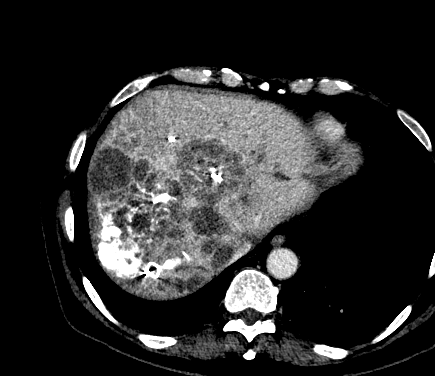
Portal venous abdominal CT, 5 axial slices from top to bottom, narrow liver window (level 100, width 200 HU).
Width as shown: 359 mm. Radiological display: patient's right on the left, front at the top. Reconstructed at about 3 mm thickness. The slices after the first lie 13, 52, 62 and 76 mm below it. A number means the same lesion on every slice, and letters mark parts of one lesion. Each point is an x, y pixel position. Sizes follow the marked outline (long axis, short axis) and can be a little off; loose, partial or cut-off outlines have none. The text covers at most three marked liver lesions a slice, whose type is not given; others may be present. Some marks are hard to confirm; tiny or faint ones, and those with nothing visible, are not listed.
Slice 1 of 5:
(1) A large heterogeneous mass lesion is seen in the liver. A markedly hyperattenuating focus of over 300 HU lies within it. Location on the image: (158, 235).
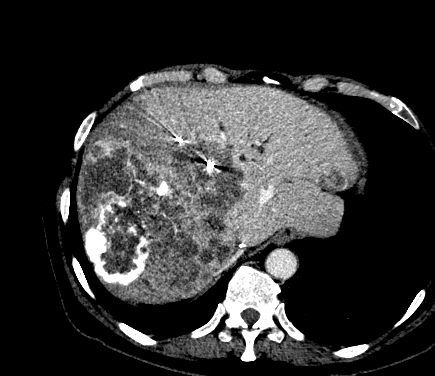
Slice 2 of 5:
Two focal liver lesions are marked on this slice. (1) Large lobulated heterogeneous lesion in the liver, abutting the liver capsule, at (163, 248). (2) Hypoattenuating lesion, 2.1 x 1.8 cm, in the left lobe, at (332, 181). Lesion 1's outline is notched, as when neighboring lesions touch. A markedly hyperattenuating focus of over 300 HU lies within it.
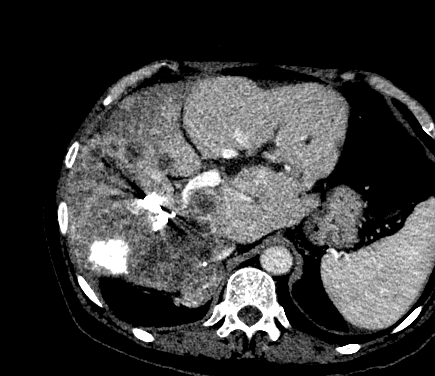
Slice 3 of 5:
This slice shows at least four marked areas, which belong to at least three liver lesions. (1a) Large lobulated heterogeneous part mainly in the right lobe, at (125, 226). (1b) 2.0 x 1.8 cm round hypoattenuating part mostly in the right hepatic lobe, at (134, 151). (3) Rounded poorly enhancing, hypoattenuating lesion, 1.5 x 1.4 cm, in the liver, at (164, 162). Part 1a's outline is notched, as when neighboring lesions touch. It contains markedly hyperattenuating material (over 500 HU).
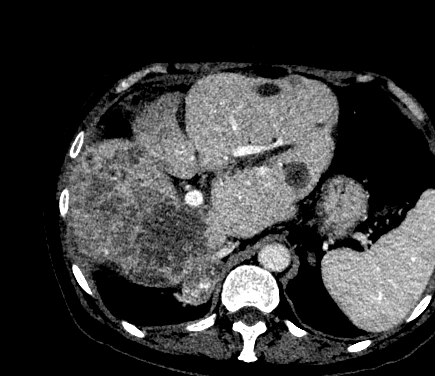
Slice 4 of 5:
There are at least six marked areas on this slice; they are parts of at least four liver lesions. (1a) Lobulated hypoattenuating part, 12.3 x 10.1 cm overall, mainly in the right lobe, at (123, 223). (4) 2.5 x 2.2 cm rounded poorly enhancing, hypoattenuating lesion in the left lobe, at (297, 176). (5) 1.9 x 1.3 cm oval hypoattenuating focal lesion in the left hepatic lobe, at (267, 88). Part 1a is hypoattenuating to the liver parenchyma by about 30 HU (75 versus 105 HU). It enhances unevenly, from about 40 to 110 HU.
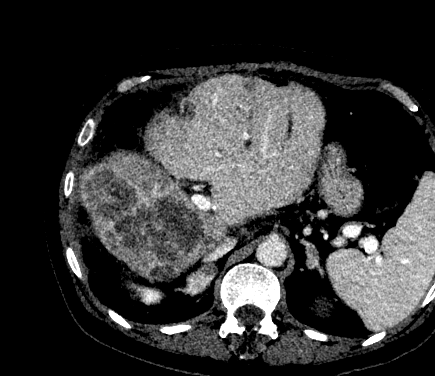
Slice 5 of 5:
Three focal liver lesions are marked on this slice. (1) Lobulated hypoattenuating mass lesion mainly in the right lobe, 11.6 x 6.8 cm overall, at (165, 236). (6) Poorly enhancing, hypoattenuating lesion in the left liver lobe, at (186, 112). (7) 1.2 x 1.1 cm round hypoattenuating lesion in the left hepatic lobe, at (250, 85). Lesion 1's attenuation is about 65 HU; the adjacent liver is about 100 HU. It enhances unevenly, from about 40 to 100 HU.
Conclusion: These slices show eight marked liver lesions in both lobes.